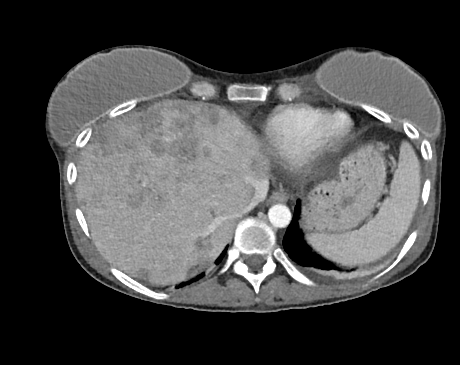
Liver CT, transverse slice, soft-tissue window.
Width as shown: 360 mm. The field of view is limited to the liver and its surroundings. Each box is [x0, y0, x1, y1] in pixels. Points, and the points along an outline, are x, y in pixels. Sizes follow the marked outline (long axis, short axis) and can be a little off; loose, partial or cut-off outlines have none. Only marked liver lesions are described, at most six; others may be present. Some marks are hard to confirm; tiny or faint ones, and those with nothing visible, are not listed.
This slice shows at least six marked areas, which belong to at least four liver lesions. (1a) Large lobulated hypoattenuating part, in the liver, at (175, 128). (1b) Ovoid hypoattenuating part, 16 by 12 mm, in the right hepatic lobe, outline 134,192 142,192 145,195 145,200 139,206 136,207 130,206 127,203 127,196. (1c) Hypoattenuating part in the right hepatic lobe, at (158, 199). (2) Round hypoattenuating focal lesion, 12 by 11 mm, in the liver, outline 199,238 207,239 209,243 209,248 207,250 199,250 196,247 195,243. (3) 13 by 10 mm rounded hypoattenuating lesion in the liver, outline 253,159 259,159 262,162 262,170 260,173 255,173 251,169 250,164. (4) Round hypoattenuating focal lesion, 10 by 9 mm, in the right hepatic lobe, posteriorly, outline 140,269 146,269 148,271 149,274 147,278 140,279 138,277 137,273. Part 1a measures about 75 HU against about 100 HU in the liver around it. It may consist of adjoining lesions.